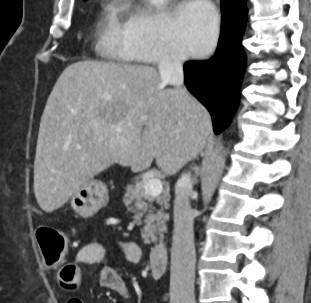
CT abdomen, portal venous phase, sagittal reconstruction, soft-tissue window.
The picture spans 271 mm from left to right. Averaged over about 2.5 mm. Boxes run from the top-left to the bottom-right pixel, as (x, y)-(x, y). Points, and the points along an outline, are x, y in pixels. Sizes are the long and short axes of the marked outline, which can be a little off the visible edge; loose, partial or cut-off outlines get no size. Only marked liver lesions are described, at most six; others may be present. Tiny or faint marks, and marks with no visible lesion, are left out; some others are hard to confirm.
Findings: There is a hypoattenuating lesion in the left lobe. It is hypoattenuating to the liver parenchyma by about 25 HU (70 versus 95 HU). Position: (112, 109).
Conclusion: Hypoattenuating lesion in the left lobe on this plane.